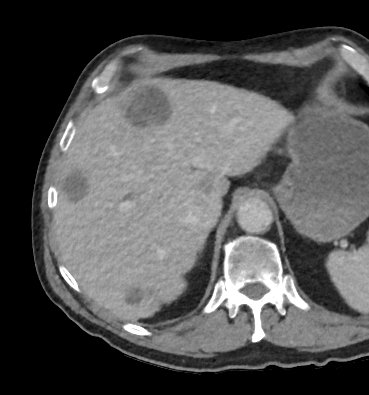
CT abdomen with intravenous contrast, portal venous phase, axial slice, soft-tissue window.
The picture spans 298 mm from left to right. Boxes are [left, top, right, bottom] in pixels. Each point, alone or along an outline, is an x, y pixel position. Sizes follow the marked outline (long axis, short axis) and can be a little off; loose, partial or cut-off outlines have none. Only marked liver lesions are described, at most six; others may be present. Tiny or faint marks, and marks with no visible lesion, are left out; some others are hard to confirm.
Three focal liver lesions are marked on this slice. (1) 44 by 37 mm round hypoattenuating focal lesion in the liver, within [118, 84, 171, 128]. (2) 26 by 23 mm round hypoattenuating lesion in the right lobe, within [61, 170, 89, 201]. (3) Rounded hypoattenuating focal lesion, 18 by 16 mm, in the right hepatic lobe, posteriorly, within [125, 286, 144, 305]. Lesion 1 is hypoattenuating to the liver parenchyma by about 60 HU (20 versus 80 HU).